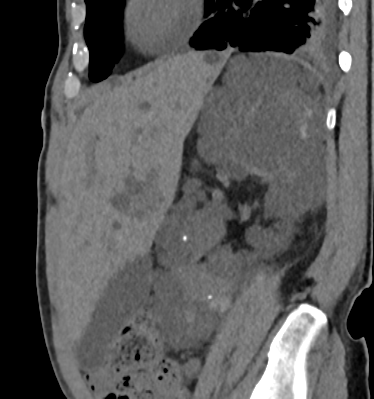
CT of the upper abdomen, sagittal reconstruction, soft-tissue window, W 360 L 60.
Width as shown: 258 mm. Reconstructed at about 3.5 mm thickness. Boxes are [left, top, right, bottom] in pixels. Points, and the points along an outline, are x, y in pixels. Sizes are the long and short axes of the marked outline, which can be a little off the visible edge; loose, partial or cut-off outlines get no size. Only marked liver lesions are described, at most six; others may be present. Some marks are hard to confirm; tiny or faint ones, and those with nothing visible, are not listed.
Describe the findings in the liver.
Four focal liver lesions are marked on this plane. (1) Hypoattenuating mass, 36 by 29 mm, in the liver, within [110, 176, 162, 218]. (2) Hypoattenuating focal lesion, 12 by 10 mm, in the right hepatic lobe, subcapsular, within [204, 51, 220, 64]. (3) 6 mm hypoattenuating lesion in the liver, within [113, 222, 119, 228]. (4) Hypoattenuating focal lesion, in the liver, at (145, 104). Lesion 3 is too small to characterize.
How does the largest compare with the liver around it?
Lesion 1's attenuation is about 30 HU; the adjacent liver is about 55 HU.